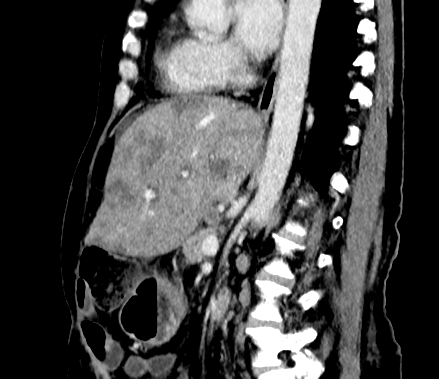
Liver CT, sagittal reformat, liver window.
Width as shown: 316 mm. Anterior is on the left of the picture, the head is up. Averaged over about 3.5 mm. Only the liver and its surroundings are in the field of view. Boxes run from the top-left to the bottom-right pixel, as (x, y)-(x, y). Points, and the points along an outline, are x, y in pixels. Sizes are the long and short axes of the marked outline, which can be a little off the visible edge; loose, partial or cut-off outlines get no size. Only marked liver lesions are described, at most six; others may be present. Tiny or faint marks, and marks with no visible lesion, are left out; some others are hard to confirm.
This plane shows three marked areas, which belong to two liver lesions. (1a) Lobulated mildly hypoattenuating part, in the left lobe, at (146, 149). (1b) 2.3 x 2.0 cm hypoattenuating part in the left hepatic lobe, within (107, 179)-(134, 209). (2) Hypoattenuating focal lesion, mainly in the left lobe, at (221, 169). Part 1a is hypoattenuating to the liver parenchyma by about 15 HU (50 versus 65 HU). It could be a cluster of lesions or two adjacent lesions that have merged.